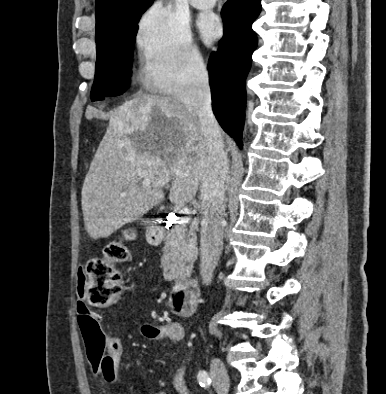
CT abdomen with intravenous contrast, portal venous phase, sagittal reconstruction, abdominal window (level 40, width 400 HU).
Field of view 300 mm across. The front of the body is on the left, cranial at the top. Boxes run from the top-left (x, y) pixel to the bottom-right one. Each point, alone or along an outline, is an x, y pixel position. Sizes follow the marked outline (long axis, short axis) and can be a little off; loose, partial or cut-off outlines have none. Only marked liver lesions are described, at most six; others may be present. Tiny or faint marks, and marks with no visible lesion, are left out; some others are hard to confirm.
FINDINGS: There is a large heterogeneously enhancing mass lesion mostly in the left hepatic lobe. It enhances only in part, measuring from about 20 to 120 HU. It lies at (159, 135).
IMPRESSION: Large heterogeneously enhancing mass lesion mostly in the left hepatic lobe.